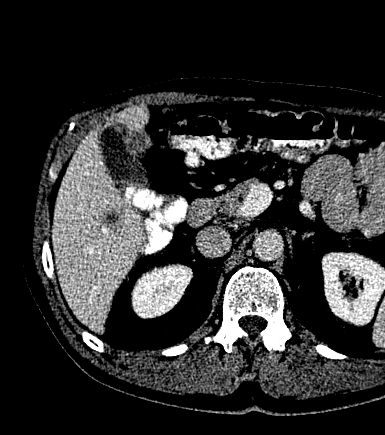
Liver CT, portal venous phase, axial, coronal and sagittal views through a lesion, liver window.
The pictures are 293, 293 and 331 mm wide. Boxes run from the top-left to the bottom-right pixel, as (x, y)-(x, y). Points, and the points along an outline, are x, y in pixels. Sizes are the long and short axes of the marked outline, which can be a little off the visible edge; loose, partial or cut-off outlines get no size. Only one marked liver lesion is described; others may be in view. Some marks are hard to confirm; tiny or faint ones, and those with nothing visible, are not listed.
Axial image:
There is a rounded hypoattenuating focal lesion in the right liver lobe, measuring about 16 x 15 mm. Its attenuation is about 65 HU; the adjacent liver is about 110 HU. Its outline runs through (110, 210) (115, 210) (121, 214) (121, 225) (115, 230) (107, 227) (102, 221) (104, 213).
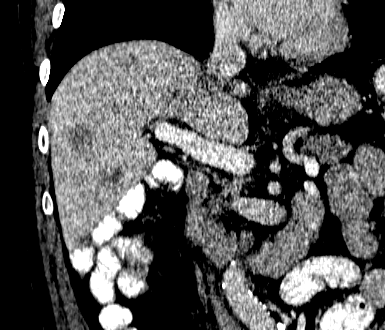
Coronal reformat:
16 x 16 mm. Its edge follows (113, 167) (118, 167) (122, 174) (122, 177) (118, 185) (111, 187) (110, 185) (105, 184) (102, 179) (102, 174) (104, 171) (112, 169).
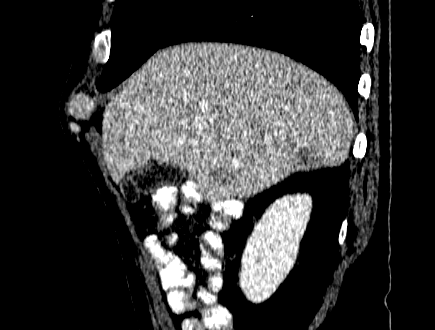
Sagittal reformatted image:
15 x 11 mm. Its outline runs through (216, 169) (222, 169) (227, 175) (228, 182) (226, 184) (219, 184) (218, 182) (214, 181) (211, 174).
Conclusion: The lesion has a longest axial diameter of 16 mm over all slices, spans 16 mm from top to bottom and holds about 2 mL.